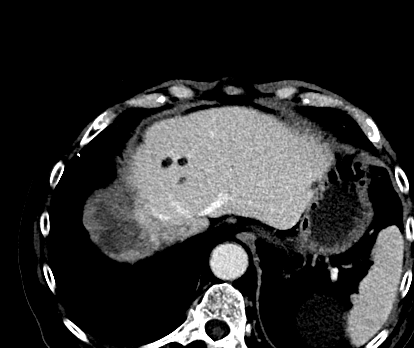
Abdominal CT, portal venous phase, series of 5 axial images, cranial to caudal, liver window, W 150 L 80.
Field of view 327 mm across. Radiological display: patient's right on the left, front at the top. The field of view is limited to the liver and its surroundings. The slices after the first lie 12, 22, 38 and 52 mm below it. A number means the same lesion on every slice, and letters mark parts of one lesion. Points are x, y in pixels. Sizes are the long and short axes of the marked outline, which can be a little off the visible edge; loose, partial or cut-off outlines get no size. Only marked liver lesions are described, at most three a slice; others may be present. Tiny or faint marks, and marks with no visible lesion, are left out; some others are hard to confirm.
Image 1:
Five focal liver lesions are marked on this slice. (1) Poorly enhancing, hypoattenuating lesion in the liver, at (111, 210). (2) Ovoid hypoattenuating lesion, 10 by 7 mm, in the liver, at (166, 162). (3) 8 mm hypoattenuating focal lesion in the liver, at (183, 161). Lesion 3 is too small to characterize. Lesion 1 measures about 50 HU against about 80 HU in the liver around it.
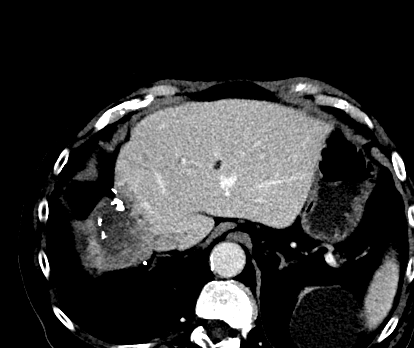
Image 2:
Two focal liver lesions are marked on this slice. (1) Heterogeneous lesion, in the liver, subcapsular, at (117, 233). (4) Hypoattenuating lesion, 7 by 5 mm, in the liver, at (217, 164). Lesion 4 is too small to characterize. Lesion 1 contains markedly hyperattenuating material (over 1000 HU).
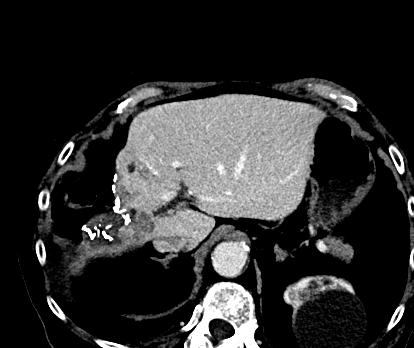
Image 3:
This slice shows two marked liver lesions. (1) Heterogeneous lesion in the liver, abutting the liver capsule, at (105, 227). (5) Hypoattenuating lesion, 7 mm, in the liver, at (131, 168). At this size, lesion 5 is too small to characterize. A markedly hyperattenuating focus of over 500 HU lies within lesion 1.
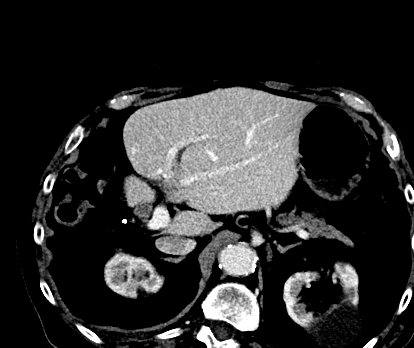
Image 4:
No marked lesion here. The liver measures about 105 HU.
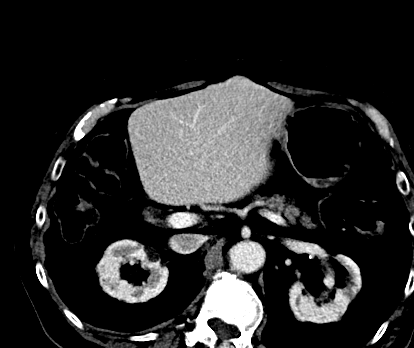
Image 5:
No marked lesion here. The liver measures about 105 HU.
Summary: Seven marked liver lesions are seen on these slices.